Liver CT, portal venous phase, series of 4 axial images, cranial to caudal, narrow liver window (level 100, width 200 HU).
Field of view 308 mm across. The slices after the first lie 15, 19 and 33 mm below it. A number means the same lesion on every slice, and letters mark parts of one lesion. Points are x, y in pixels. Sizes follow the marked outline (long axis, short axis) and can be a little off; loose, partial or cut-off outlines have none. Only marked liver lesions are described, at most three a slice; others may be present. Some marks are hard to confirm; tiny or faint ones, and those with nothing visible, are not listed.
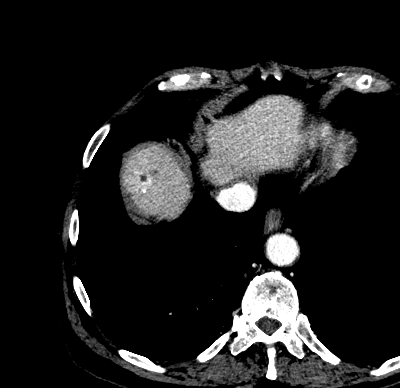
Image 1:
Two focal liver lesions are marked on this slice. (1) Hypoattenuating lesion, in the right lobe, at (154, 172). It is larger on the slices above. (2) Hypoattenuating lesion, 0.4 cm, in the right liver lobe, at (143, 178). Lesion 2 is too small to characterize.
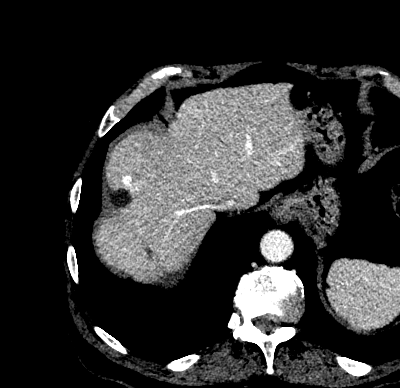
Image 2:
(3) A hypoattenuating focal lesion is seen in the right liver lobe; it measures about 1.8 x 1.4 cm on this slice. It measures about 15 HU against about 120 HU in the liver around it. Its margin is well defined.
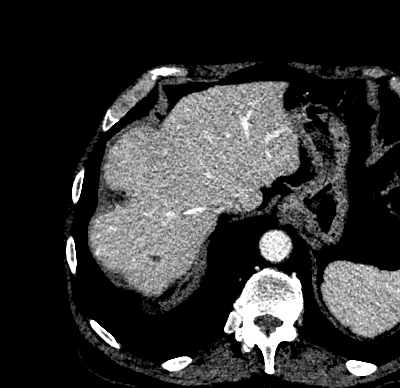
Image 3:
Two marked liver lesions are seen on this slice. (3) Hypoattenuating focal lesion in the right lobe, at (119, 197). (4) Hypoattenuating lesion, 0.7 x 0.5 cm, in the right liver lobe, posteriorly, at (155, 258). Lesion 3 measures about 35 HU against about 120 HU in the liver around it.
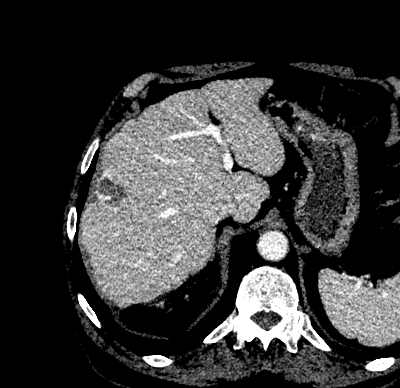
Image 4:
(5) A hypoattenuating focal lesion is seen in the right liver lobe. It measures about 70 HU against about 120 HU in the liver around it. It lies at (106, 188).
Summary: Five marked liver lesions are seen on these slices in the right lobe.